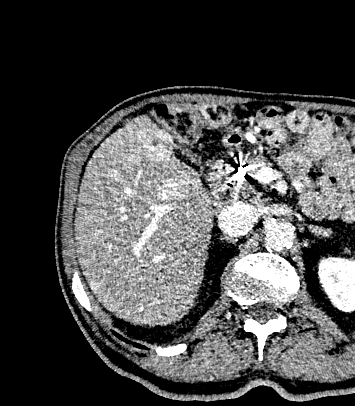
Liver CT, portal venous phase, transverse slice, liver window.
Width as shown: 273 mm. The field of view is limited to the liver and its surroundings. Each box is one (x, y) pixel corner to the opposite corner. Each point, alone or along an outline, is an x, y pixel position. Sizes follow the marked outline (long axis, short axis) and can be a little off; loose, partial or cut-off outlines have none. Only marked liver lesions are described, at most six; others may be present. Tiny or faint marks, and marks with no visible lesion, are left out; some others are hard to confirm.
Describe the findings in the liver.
There is a hyperattenuating lesion in the liver.
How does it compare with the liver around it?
It measures about 100 HU against about 75 HU in the liver around it.
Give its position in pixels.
Location on the image: (160, 145).